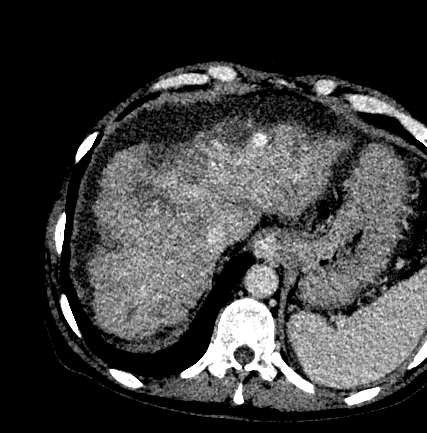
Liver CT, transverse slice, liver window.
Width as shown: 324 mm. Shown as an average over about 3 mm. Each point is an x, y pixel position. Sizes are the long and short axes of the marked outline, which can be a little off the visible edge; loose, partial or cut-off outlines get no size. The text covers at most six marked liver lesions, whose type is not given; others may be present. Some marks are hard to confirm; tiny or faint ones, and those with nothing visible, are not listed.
{"findings": "One marked liver lesion appears as two separate parts on this slice. (1a) Hypoattenuating part, 26 by 22 mm, in the left liver lobe, at (233, 131). (1b) 10 by 9 mm round hyperattenuating part in the left hepatic lobe, at (260, 139).", "appearance": "Part 1a is hypoattenuating to the liver parenchyma by about 35 HU (50 versus 85 HU)."}